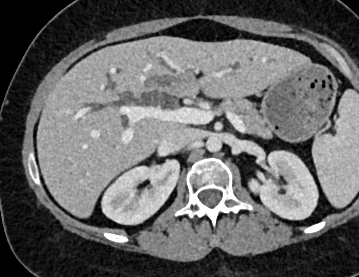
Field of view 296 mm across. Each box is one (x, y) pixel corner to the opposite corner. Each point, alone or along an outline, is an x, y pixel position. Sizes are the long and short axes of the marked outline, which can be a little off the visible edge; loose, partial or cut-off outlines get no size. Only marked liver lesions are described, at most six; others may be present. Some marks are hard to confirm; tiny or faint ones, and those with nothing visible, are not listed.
CT of the upper abdomen with intravenous contrast, portal venous phase, axial image, abdominal window (level 50, width 350 HU).
There is a hypoattenuating lesion in the liver. It is hypoattenuating to the liver parenchyma by about 30 HU (65 versus 95 HU). It enhances only in part, measuring from about 20 to 90 HU. It lies at (166, 85).